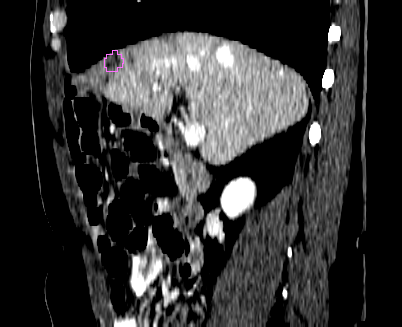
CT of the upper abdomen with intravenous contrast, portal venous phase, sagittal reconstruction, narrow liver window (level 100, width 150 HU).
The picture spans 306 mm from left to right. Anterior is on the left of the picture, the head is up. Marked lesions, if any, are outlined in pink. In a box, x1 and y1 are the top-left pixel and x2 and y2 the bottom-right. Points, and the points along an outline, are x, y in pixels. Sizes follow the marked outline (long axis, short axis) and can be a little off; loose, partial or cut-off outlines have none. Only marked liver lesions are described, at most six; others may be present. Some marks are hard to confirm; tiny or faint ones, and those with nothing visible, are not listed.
Hypoattenuating lesion in the liver, subcapsular, about 16 by 13 mm. Its attenuation is about 60 HU; the adjacent liver is about 105 HU.